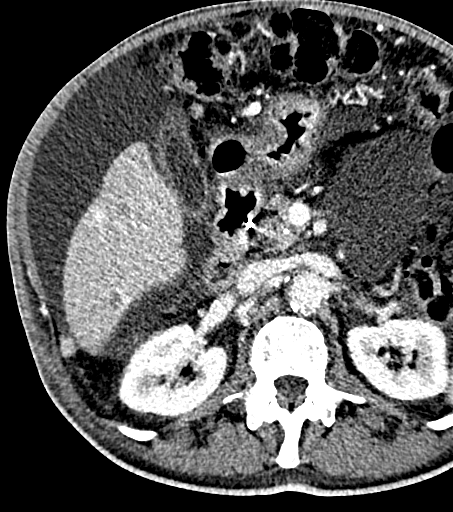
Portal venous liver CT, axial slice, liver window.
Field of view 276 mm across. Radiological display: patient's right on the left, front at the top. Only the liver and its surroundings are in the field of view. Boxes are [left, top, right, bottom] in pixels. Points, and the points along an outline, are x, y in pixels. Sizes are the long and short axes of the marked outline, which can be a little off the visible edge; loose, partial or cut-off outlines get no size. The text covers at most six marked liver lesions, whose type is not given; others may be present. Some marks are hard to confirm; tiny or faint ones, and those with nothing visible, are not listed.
This slice shows two marked liver lesions. (1) 10 by 8 mm rounded hypoattenuating focal lesion in the right lobe, outline 112,293 116,293 120,298 120,303 116,308 111,307 107,301 109,295. (2) Hyperattenuating lesion, in the right lobe, at (100, 214). It is larger on the slices above. Lesion 1's attenuation is about 50 HU; the adjacent liver is about 80 HU.